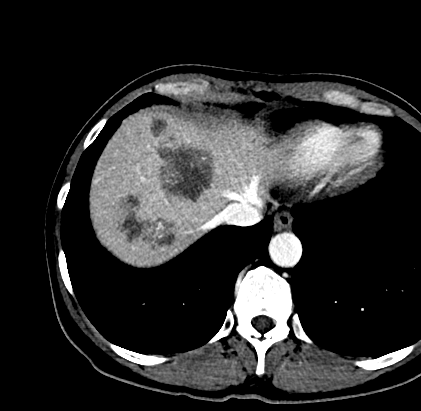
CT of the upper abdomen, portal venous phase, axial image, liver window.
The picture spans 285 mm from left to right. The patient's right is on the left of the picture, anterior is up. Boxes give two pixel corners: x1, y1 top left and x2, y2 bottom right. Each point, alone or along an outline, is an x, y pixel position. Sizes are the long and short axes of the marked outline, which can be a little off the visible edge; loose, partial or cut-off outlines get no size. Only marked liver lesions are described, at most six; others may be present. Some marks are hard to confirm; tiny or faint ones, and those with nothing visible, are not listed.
There are four marked areas on this slice; they are parts of three liver lesions. (1) Round poorly enhancing, hypoattenuating lesion, 43 x 39 mm, in the liver, outline 169,144 184,145 202,149 209,152 211,155 212,178 210,184 194,200 170,195 163,188 160,170 164,162 159,155 158,150 161,146. (2a) 30 x 17 mm hypoattenuating part in the right lobe, outline 128,196 133,196 138,200 136,215 144,226 141,234 131,240 127,238 119,222 122,203. (2b) Hypoattenuating part in the right lobe, at (162, 234). (3) Poorly enhancing, hypoattenuating lesion, 12 x 10 mm, in the liver, outline 155,119 161,119 165,122 164,131 158,135 155,135 151,129 152,123. Lesion 1 is hypoattenuating to the liver parenchyma by about 55 HU (60 versus 115 HU).